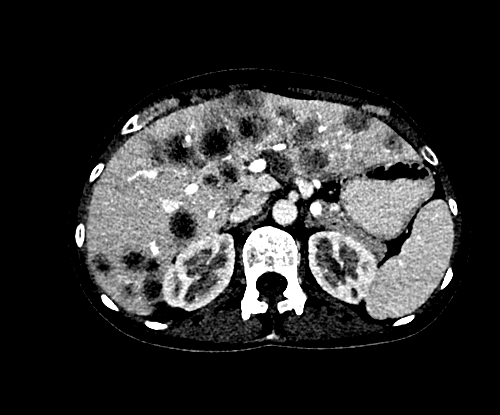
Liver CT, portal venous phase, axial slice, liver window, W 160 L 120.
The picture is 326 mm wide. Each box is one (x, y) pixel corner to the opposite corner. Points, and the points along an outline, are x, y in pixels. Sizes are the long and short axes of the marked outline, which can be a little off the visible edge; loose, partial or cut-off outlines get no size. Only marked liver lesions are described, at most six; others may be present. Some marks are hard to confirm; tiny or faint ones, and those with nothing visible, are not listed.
There are seven marked areas on this slice; they are parts of five liver lesions. (1) Large hypoattenuating mass, in the liver, at (250, 118). (2a) Hypoattenuating part in the right hepatic lobe, posteriorly, 37 x 17 mm overall, within (121, 251) to (163, 299). (3) Rounded poorly enhancing, hypoattenuating lesion, 21 x 18 mm, in the right hepatic lobe, within (169, 210) to (196, 240). (4a) Hypoattenuating part, 19 x 15 mm, in the left liver lobe, within (343, 109) to (371, 132). (5) 13 x 10 mm hypoattenuating lesion in the right lobe, posteriorly, within (92, 254) to (110, 272). (4b) Ovoid hypoattenuating part, 14 x 9 mm, in the left liver lobe, within (381, 135) to (400, 151). Lesion 1 measures about 95 HU against about 140 HU in the liver around it. It is partially enhancing, ranging from about 35 to 145 HU. It may consist of adjoining lesions.